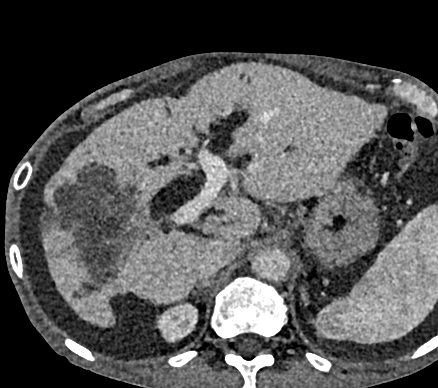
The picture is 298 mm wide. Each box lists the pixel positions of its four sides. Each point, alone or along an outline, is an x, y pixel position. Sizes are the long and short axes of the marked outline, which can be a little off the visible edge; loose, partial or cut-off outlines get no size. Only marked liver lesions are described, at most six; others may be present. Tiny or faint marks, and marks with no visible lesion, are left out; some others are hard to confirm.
CT abdomen with intravenous contrast, portal venous phase, axial slice, liver window, W 200 L 80.
Description: There is a large lobulated poorly enhancing, hypoattenuating lesion in the right liver lobe. It is hypoattenuating to the liver parenchyma by about 45 HU (50 versus 95 HU). It may consist of adjoining lesions. Position: (104, 221).
IMPRESSION: Large lobulated poorly enhancing, hypoattenuating lesion in the right liver lobe on this slice.